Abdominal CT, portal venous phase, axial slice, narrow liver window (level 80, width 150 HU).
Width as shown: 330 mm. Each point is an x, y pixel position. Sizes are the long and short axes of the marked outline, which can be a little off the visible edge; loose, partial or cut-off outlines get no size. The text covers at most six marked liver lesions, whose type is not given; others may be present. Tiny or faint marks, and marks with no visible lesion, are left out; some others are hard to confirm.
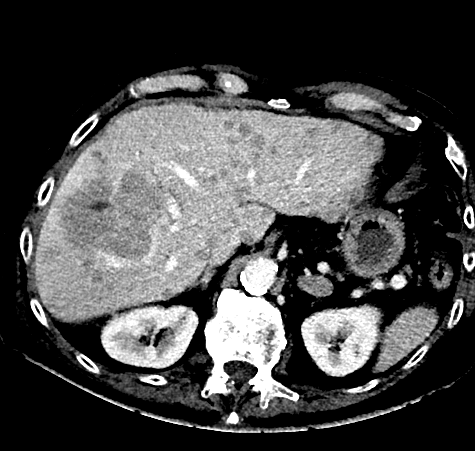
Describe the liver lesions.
This slice shows at least four marked areas, which belong to at least three liver lesions. (1a) Hypoattenuating part, 76 by 66 mm, mainly in the right lobe, at (114, 213). (2) 7 mm hypoattenuating lesion in the left lobe, at (243, 131). (1b) 8 by 6 mm hypoattenuating part in the right lobe, toward the front, at (96, 154). (3) 5 mm hypoattenuating focal lesion in the left hepatic lobe, at (228, 124). At this size, lesions 2 and 3 are too small to characterize.
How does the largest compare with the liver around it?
Part 1a's attenuation is about 85 HU; the adjacent liver is about 110 HU.